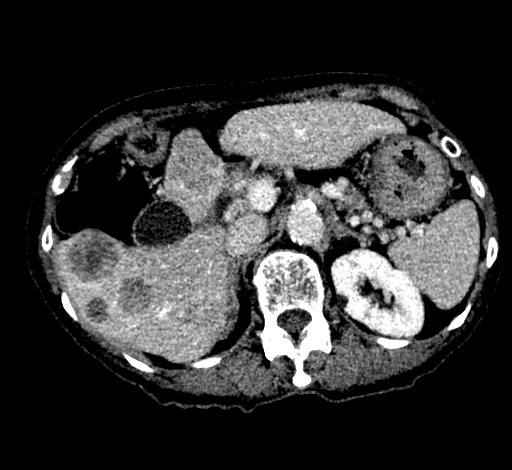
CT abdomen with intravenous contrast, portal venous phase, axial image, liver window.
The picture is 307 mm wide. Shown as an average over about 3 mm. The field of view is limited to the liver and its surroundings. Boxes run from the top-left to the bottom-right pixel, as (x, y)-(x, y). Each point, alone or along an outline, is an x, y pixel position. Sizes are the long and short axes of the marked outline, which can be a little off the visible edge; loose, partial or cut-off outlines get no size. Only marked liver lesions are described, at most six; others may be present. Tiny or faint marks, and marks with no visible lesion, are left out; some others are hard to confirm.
{"findings": "There are at least three marked areas on this slice; they are parts of at least two liver lesions. (1a) Rounded hypoattenuating part, 31 by 30 mm, in the right liver lobe, abutting the liver capsule, within (67, 232)-(118, 281). (1b) Rounded hypoattenuating part, 23 by 22 mm, in the right lobe, within (117, 279)-(152, 313). (2) 15 by 14 mm round hypoattenuating lesion in the right liver lobe, within (86, 298)-(108, 321).", "appearance": "Part 1a measures about 70 HU against about 115 HU in the liver around it.", "impression": "Multiple liver lesions in the right lobe, up to 3.1 cm here. All are hypoattenuating to the liver."}